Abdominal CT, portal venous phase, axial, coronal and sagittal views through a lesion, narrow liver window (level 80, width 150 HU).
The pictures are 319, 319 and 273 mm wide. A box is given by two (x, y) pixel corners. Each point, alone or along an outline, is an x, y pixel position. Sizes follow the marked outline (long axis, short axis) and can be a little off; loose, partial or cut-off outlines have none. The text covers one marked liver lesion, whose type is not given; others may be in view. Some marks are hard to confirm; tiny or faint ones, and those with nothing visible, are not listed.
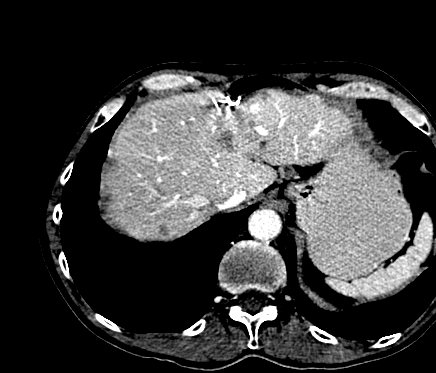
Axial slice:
Hypoattenuating lesion in the left liver lobe, about 16 x 11 mm. It is hypoattenuating to the liver parenchyma by about 35 HU (75 versus 110 HU). Location on the image: (219, 131)-(236, 151).
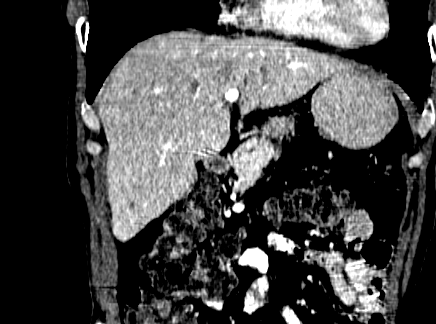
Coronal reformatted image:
Location on the image: (227, 70).
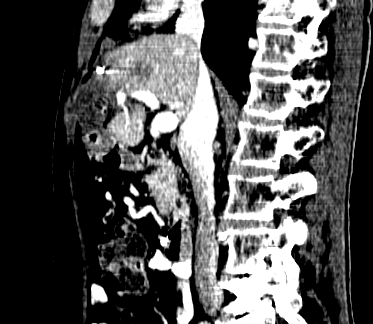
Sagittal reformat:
16 x 14 mm. Position: (131, 61)-(150, 79).
Conclusion: Hypoattenuating lesion in the left liver lobe.